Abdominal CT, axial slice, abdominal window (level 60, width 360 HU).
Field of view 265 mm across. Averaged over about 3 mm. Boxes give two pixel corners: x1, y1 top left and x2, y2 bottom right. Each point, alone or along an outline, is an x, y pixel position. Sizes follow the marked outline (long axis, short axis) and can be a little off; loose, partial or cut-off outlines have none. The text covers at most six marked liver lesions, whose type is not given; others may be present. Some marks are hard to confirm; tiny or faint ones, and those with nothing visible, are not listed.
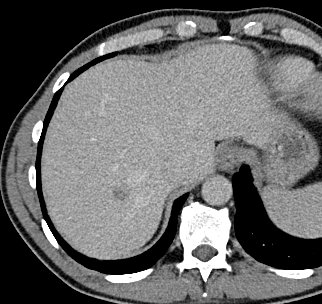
Findings: An ovoid hypoattenuating lesion is seen in the right lobe; it measures about 1.3 x 1.0 cm on this slice. It measures about 65 HU against about 110 HU in the liver around it. Outline: 115,188 122,189 127,193 127,196 124,199 115,198 113,195 113,190.
Impression: Ovoid hypoattenuating lesion, 1.3 cm, in the right lobe.